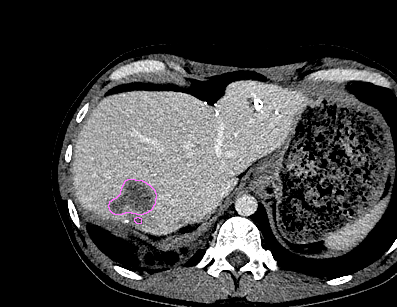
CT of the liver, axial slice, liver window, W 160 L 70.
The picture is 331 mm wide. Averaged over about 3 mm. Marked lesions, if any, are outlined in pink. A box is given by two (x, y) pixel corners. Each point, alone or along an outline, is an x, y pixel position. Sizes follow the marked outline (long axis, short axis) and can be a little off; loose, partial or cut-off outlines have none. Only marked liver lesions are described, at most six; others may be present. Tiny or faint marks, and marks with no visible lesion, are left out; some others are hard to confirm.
One marked liver lesion appears as two separate parts on this slice. (1a) 40 x 29 mm hypoattenuating part in the right liver lobe, toward the back, at (137, 197). (1b) Hypoattenuating part, 5 mm, in the right hepatic lobe, toward the back, at (137, 220). Part 1a measures about 50 HU against about 90 HU in the liver around it.